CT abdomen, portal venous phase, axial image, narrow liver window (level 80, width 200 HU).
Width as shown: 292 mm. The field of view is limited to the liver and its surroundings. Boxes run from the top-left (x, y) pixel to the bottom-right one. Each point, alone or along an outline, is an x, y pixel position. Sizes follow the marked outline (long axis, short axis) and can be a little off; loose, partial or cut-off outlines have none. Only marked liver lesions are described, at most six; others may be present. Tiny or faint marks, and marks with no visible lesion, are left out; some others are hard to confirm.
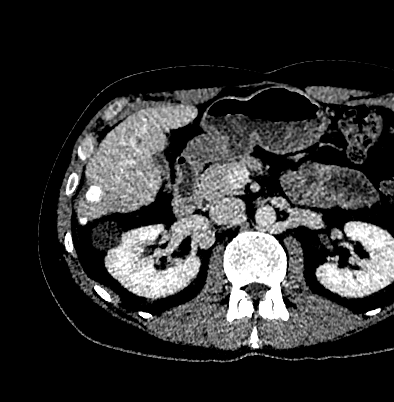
On this image: Round markedly hyperattenuating lesion in the right lobe, about 12 by 11 mm. It contains markedly hyperattenuating material (over 300 HU) at (95, 197). Its bounding box is (86, 186) to (100, 200).
Impression: Round markedly hyperattenuating lesion in the right lobe, up to 1.2 cm here.